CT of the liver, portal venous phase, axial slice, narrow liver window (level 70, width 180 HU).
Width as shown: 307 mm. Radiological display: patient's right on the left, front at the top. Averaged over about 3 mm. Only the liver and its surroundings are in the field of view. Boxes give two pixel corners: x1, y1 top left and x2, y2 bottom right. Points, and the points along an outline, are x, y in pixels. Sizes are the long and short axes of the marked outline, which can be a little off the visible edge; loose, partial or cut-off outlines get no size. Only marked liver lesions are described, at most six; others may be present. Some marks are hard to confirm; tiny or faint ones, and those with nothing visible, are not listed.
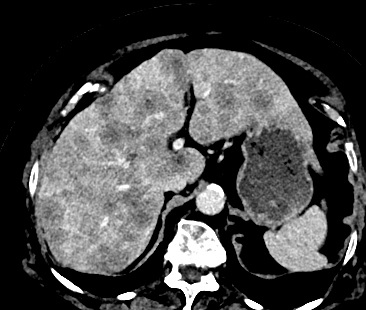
On this image: This slice shows at least nine marked areas, which belong to at least three liver lesions. (1a) Large part with heterogeneous enhancement, in the left liver lobe, at (242, 89). (1b) Large hypoattenuating part, in the liver, at (158, 108). (1c) Hypoattenuating part, mainly in the right lobe, at (132, 212). (1d) Lobulated hypoattenuating part, in the liver, at (162, 164). (1e) Hypoattenuating part in the right hepatic lobe, posteriorly, subcapsular, at (104, 259). (2) Hypoattenuating lesion, in the left hepatic lobe, at (171, 64).
IMPRESSION: Multiple liver lesions in both lobes.